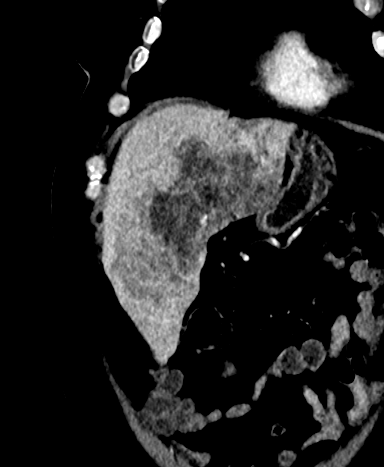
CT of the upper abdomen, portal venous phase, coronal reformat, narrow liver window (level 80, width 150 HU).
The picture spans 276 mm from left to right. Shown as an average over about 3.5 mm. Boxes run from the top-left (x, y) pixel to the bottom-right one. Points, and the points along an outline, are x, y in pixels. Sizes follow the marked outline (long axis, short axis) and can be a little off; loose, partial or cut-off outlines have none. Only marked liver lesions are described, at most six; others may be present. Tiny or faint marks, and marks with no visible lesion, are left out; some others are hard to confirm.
This plane shows a hypoattenuating mass mostly in the left hepatic lobe, about 14.1 x 7.5 cm overall. It is hypoattenuating to the liver parenchyma by about 30 HU (65 versus 95 HU). It is partially enhancing, ranging from about 35 to 95 HU. It could be a cluster of lesions or two adjacent lesions that have merged. Outline: 228,135 277,171 276,190 255,199 208,232 199,265 186,277 192,284 186,293 160,304 130,297 109,272 124,221 136,217 136,202 145,193 165,191 172,184 177,172 173,153 184,139 196,136 210,143.